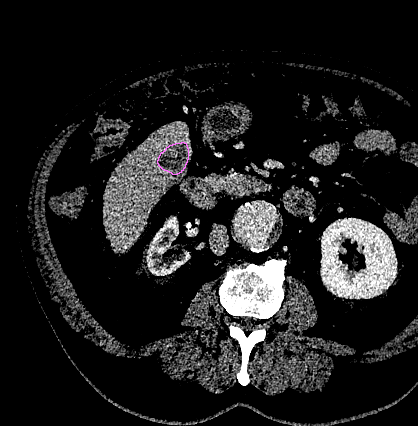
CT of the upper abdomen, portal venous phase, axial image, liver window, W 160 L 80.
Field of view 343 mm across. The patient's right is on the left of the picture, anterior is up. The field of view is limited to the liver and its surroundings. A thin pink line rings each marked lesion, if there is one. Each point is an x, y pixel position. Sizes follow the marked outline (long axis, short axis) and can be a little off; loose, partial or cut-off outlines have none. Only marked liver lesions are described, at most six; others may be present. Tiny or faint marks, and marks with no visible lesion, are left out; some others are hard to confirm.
{"findings": "There is a poorly enhancing, hypoattenuating lesion in the liver, measuring about 27 x 21 mm.", "appearance": "It measures about 40 HU against about 80 HU in the liver around it.", "impression": "Poorly enhancing, hypoattenuating lesion, 2.7 cm, in the liver."}